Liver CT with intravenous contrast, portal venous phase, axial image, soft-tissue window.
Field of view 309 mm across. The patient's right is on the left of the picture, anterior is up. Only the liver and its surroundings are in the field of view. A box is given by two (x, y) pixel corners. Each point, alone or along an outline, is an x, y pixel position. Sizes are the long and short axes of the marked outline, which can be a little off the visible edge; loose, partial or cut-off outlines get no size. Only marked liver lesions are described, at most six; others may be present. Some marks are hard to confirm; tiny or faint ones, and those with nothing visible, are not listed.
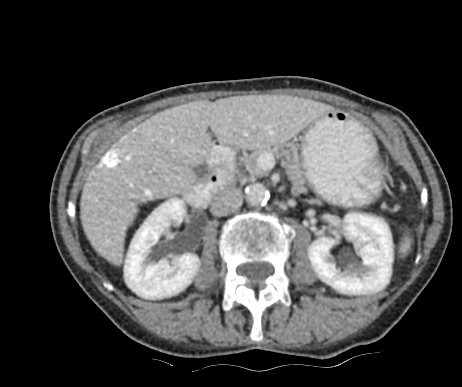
Rounded markedly hyperattenuating lesion in the right liver lobe, about 1.2 x 1.1 cm. Outline: (109, 151) (113, 152) (117, 157) (116, 164) (112, 168) (104, 167) (101, 162) (103, 155).